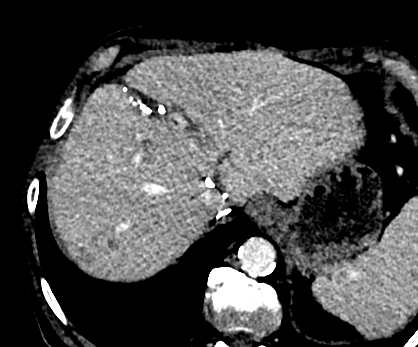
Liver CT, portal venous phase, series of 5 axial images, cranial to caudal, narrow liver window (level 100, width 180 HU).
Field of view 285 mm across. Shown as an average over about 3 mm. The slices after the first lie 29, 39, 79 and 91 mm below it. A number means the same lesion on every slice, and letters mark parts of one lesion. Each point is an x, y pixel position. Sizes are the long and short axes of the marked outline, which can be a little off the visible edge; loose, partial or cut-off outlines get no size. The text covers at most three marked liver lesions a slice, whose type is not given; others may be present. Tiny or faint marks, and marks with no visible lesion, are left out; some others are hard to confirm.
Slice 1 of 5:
(1) A hypoattenuating focal lesion is seen in the right lobe, posteriorly. Location on the image: (111, 243).
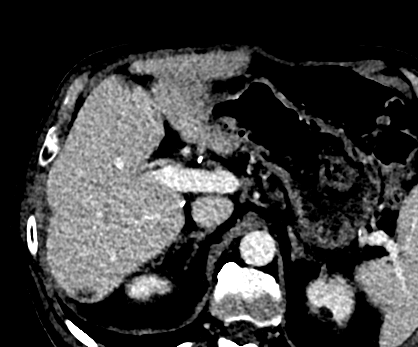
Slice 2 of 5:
(2) This slice shows an ovoid hypoattenuating, poorly enhancing focal lesion in the right lobe, toward the back, subcapsular, about 14 x 10 mm. It is hypoattenuating to the liver parenchyma by about 65 HU (55 versus 120 HU). Location on the image: (85, 294).
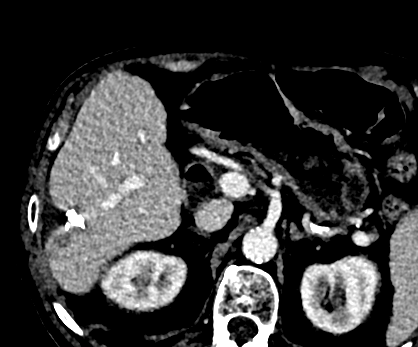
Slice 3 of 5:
(3) This slice shows a hypoattenuating focal lesion in the right lobe, toward the back, about 13 x 10 mm. Its attenuation is about 80 HU; the adjacent liver is about 110 HU. It lies at (61, 240).
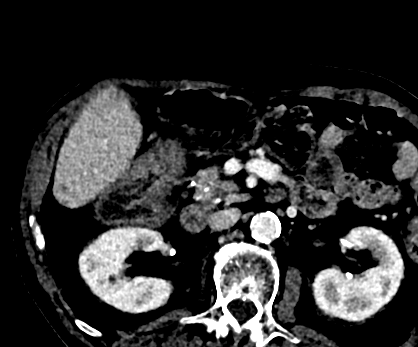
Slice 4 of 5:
(4) This slice shows a hypoattenuating lesion in the right hepatic lobe, about 6 mm. It is too small to characterize. Position: (63, 187).
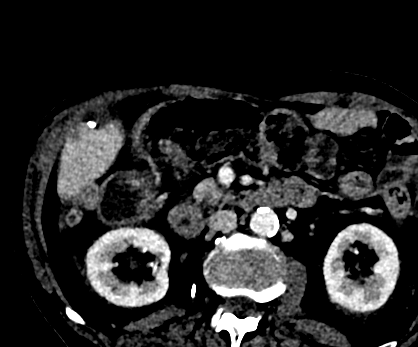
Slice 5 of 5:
(5) Hypoattenuating lesion in the right hepatic lobe, about 6 mm. At this size it is too small to characterize. It lies at (75, 136).
Impression: These slices show five marked liver lesions in the right lobe. The largest by volume has a longest axial diameter of 13 mm over all slices, spans 20 mm from top to bottom and holds about 1.1 mL.